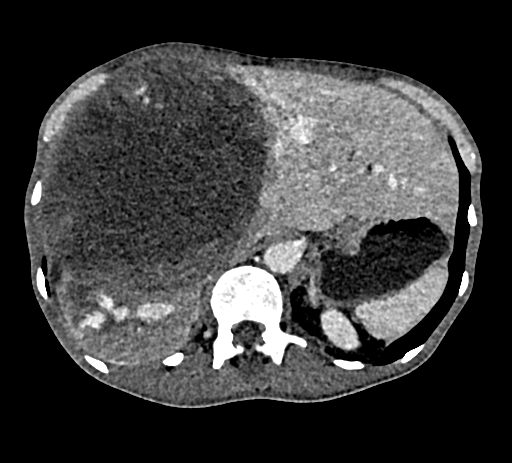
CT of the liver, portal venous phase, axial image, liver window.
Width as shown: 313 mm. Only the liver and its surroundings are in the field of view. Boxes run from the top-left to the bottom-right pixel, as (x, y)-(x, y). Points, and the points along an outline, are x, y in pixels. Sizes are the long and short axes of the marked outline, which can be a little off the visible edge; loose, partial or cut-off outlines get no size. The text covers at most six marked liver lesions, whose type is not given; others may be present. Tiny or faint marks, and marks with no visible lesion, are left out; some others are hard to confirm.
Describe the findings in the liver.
This slice shows a large poorly enhancing, hypoattenuating mass lesion in the liver.
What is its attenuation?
It measures about 40 HU against about 100 HU in the liver around it.
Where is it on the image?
Position: (163, 166).